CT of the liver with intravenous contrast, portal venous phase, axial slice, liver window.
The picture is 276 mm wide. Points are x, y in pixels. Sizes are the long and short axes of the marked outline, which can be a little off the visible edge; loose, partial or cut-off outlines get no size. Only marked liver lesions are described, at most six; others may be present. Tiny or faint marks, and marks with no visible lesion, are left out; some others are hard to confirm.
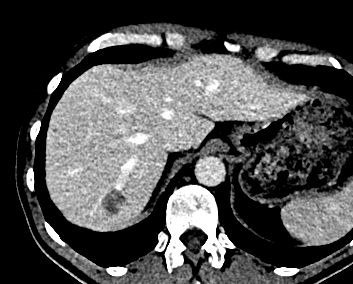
- Findings: There is a hypoattenuating focal lesion in the right liver lobe, posteriorly, measuring about 1.9 x 1.6 cm.
- Appearance: It measures about 70 HU against about 115 HU in the liver around it.
- Impression: Hypoattenuating focal lesion in the right liver lobe, 1.9 cm on this slice.